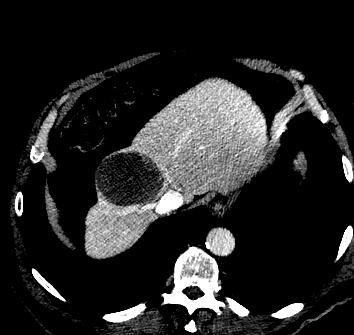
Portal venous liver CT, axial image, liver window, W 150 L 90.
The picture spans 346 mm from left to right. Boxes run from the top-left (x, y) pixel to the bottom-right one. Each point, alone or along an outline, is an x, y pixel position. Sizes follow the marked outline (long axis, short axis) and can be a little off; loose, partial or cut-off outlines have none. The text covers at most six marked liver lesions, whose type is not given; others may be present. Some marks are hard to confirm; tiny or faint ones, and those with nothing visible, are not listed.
{"findings": "Hypoattenuating mass lesion in the liver, subcapsular, about 6.7 x 5.4 cm.", "appearance": "It measures about 30 HU against about 110 HU in the liver around it. It is well defined.", "position": "Its bounding box is (95, 152) to (162, 206).", "impression": "Hypoattenuating mass lesion in the liver, up to 6.7 cm here."}